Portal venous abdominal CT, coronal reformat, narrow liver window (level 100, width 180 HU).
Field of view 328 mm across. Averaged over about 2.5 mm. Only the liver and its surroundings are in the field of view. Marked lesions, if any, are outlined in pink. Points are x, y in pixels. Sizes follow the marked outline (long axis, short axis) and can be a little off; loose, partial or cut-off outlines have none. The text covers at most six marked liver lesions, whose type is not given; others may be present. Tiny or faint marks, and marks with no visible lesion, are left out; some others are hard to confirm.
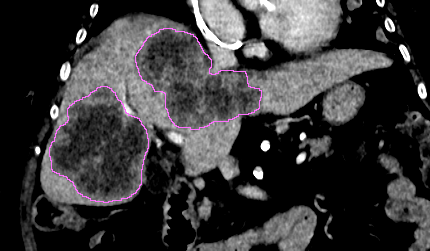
One marked liver lesion appears as two separate parts on this plane. (1a) 88 by 75 mm hypoattenuating part in the right hepatic lobe, at (101, 149). (1b) Lobulated hypoattenuating part in the liver, 101 by 59 mm overall, at (173, 62). Part 1a is hypoattenuating to the liver parenchyma by about 65 HU (45 versus 110 HU). It is partially enhancing, ranging from about 30 to 85 HU.